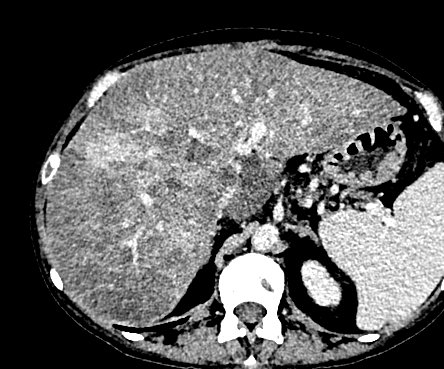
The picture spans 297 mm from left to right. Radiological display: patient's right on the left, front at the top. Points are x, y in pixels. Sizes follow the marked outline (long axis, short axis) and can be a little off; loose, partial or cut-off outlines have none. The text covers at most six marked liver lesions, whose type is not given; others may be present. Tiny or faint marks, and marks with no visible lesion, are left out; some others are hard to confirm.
CT abdomen, axial image, liver window.
FINDINGS: This slice shows at least six marked areas, which belong to at least two liver lesions. (1a) Large mildly hypoattenuating part in the right hepatic lobe, at (136, 308). (2a) Lobulated slightly hypoattenuating part in the liver, at (114, 112). (2b) Hypoattenuating part, in the liver, at (174, 146). (1b) Hypoattenuating part in the liver, at (245, 175). (1c) Faintly hypoattenuating part in the right lobe, at (72, 159). (1d) Round hypoattenuating part, 1.2 x 1.1 cm, in the liver, at (171, 186). Part 1a's attenuation is about 30 HU; the adjacent liver is about 45 HU. It could be a cluster of lesions or two adjacent lesions that have merged.
Impression: Multiple liver lesions. All are hypoattenuating to the liver.